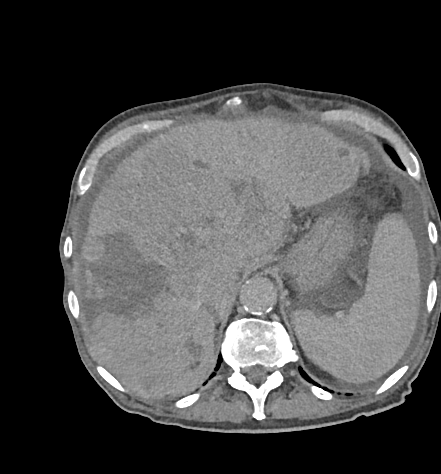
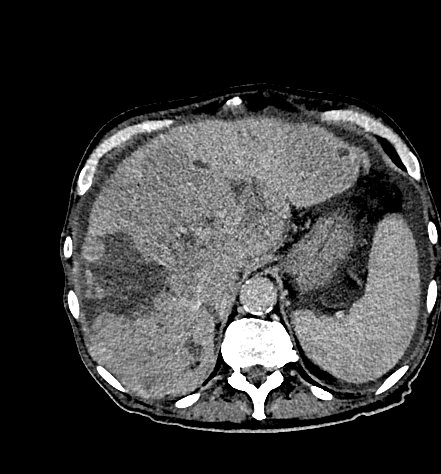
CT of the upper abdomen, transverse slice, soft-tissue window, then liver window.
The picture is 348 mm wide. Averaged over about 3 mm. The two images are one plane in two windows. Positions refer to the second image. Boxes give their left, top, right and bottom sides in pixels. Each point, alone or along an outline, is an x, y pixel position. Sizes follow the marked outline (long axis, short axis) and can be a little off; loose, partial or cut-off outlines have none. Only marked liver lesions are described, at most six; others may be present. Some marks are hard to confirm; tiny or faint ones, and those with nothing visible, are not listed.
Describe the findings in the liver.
At least two marked liver lesions are seen on this slice. (1) Oval heterogeneous mass lesion, 13.8 x 8.8 cm, mainly in the right lobe, within left=79, top=232, right=207, bottom=395. (2) Round hypoattenuating focal lesion, 1.0 x 0.8 cm, in the left hepatic lobe, within left=337, top=148, right=348, bottom=157.
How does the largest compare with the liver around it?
Lesion 1's attenuation is heterogeneous, from about 20 to 75 HU.